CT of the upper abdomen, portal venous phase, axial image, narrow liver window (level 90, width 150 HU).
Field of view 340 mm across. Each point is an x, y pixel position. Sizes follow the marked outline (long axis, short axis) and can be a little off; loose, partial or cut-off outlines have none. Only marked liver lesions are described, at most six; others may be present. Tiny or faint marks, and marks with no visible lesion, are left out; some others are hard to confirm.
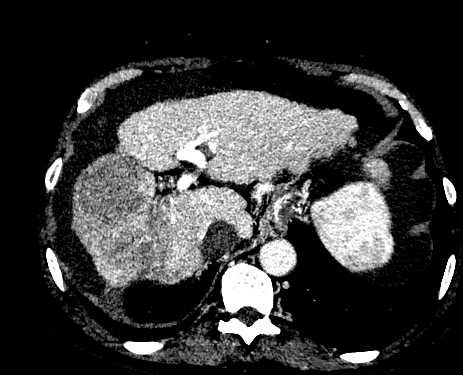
FINDINGS: At least two marked liver lesions are seen on this slice. (1) Round hypoattenuating mass, 5.8 x 5.0 cm, in the right hepatic lobe, at (111, 189). (2) Slightly hypoattenuating mass, in the right liver lobe, at (146, 249). Lesion 1 measures about 85 HU against about 110 HU in the liver around it.
Impression: Multiple liver lesions in the right lobe.